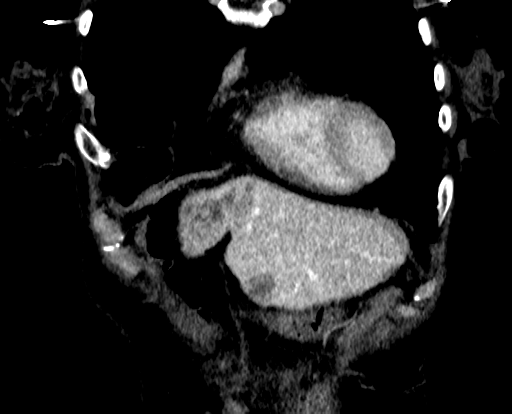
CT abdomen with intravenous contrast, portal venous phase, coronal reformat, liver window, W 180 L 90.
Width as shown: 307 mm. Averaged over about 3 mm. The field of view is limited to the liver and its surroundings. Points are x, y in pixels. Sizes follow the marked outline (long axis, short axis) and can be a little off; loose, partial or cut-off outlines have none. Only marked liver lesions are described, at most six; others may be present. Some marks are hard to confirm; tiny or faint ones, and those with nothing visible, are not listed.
On this image: Two focal liver lesions are marked on this plane. (1) Hypoattenuating mass lesion, in the liver, at (204, 217). (2) 15 by 12 mm hypoattenuating lesion in the left liver lobe, at (262, 285). Lesion 1 measures about 95 HU against about 120 HU in the liver around it. It shows heterogeneous contrast enhancement, from about 65 to 115 HU.
Impression: Multiple liver lesions.